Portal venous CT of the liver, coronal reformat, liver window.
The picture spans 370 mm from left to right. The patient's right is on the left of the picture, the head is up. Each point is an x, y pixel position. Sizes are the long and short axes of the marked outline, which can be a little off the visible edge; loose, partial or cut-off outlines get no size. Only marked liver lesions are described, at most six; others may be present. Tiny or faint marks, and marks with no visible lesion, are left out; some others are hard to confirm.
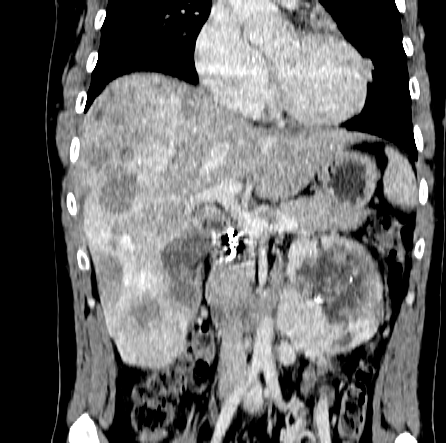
This plane shows four marked areas, which belong to three liver lesions. (1) Large lobulated lesion with heterogeneous contrast enhancement mostly in the right hepatic lobe, at (127, 134). (2) 42 x 20 mm hypoattenuating mass lesion in the right liver lobe, at (109, 269). (3a) Hypoattenuating part, in the right liver lobe, at (146, 309). (3b) Lobulated hypoattenuating part, in the right liver lobe, at (172, 294). Lesion 1's values run from about 50 to 105 HU. Its outline is notched, as when neighboring lesions touch.